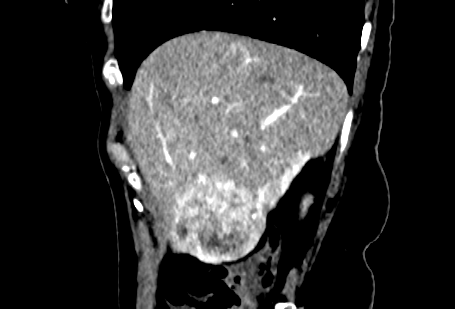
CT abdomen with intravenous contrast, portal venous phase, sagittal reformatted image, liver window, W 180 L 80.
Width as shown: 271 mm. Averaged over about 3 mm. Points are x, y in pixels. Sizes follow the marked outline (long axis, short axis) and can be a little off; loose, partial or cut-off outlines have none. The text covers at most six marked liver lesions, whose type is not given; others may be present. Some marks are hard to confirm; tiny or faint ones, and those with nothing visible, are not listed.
{"findings": "This plane shows a lobulated mass lesion with heterogeneous contrast enhancement in the right hepatic lobe.", "appearance": "Its values run from about 55 to 155 HU. It may consist of adjoining lesions.", "position": "(209, 224).", "impression": "Lobulated mass lesion with heterogeneous contrast enhancement in the right hepatic lobe on this plane."}